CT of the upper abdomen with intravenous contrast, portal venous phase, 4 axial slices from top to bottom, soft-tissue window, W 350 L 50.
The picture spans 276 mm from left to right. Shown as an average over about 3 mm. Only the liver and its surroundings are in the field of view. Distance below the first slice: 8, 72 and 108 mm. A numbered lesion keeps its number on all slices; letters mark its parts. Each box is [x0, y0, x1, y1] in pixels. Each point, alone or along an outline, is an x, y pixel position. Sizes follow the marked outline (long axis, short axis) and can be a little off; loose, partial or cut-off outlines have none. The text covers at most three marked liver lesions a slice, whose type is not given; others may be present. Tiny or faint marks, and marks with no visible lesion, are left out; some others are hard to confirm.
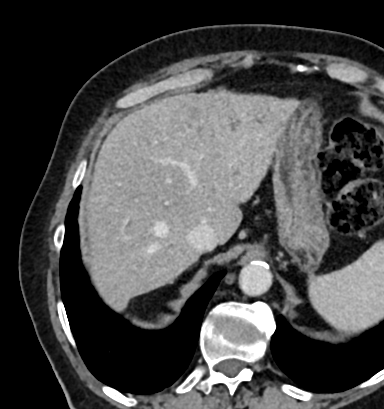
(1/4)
(1) There is a hypoattenuating lesion in the left lobe. This slice passes near its upper end. Position: (194, 112).
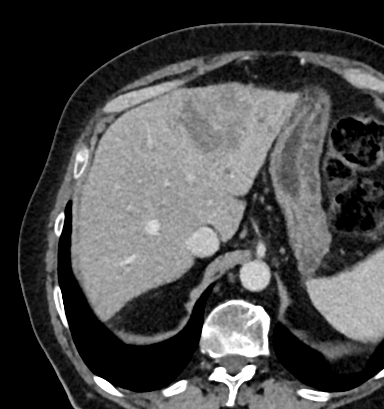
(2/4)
(1) Hypoattenuating lesion in the left lobe, about 55 x 47 mm. Its attenuation is about 70 HU; the adjacent liver is about 100 HU. Its bounding box is [175, 85, 249, 152].
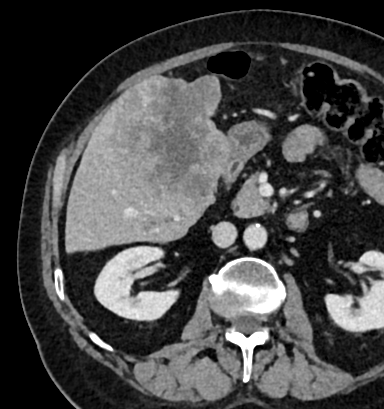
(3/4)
(1) There is a hypoattenuating mass lesion in the liver, measuring about 97 x 85 mm. It measures about 60 HU against about 100 HU in the liver around it. It enhances only in part, measuring from about 25 to 95 HU. Location on the image: [109, 79, 226, 208].
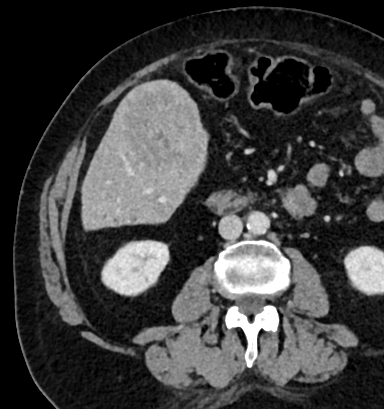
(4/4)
(1) A large faintly hypoattenuating lesion is seen in the liver. It measures about 85 HU against about 100 HU in the liver around it. It lies at (154, 123).
IMPRESSION: These slices show one marked liver lesion in both lobes.